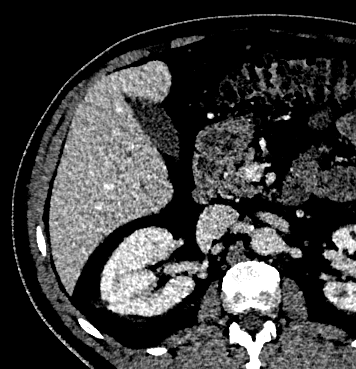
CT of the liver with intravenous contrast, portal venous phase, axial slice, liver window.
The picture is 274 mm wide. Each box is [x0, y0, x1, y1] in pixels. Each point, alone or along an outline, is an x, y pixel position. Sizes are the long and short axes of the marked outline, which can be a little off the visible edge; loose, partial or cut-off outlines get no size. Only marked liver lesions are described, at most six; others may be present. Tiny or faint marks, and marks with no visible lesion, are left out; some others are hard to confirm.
Description: Hypoattenuating lesion in the right liver lobe, about 5 mm. At this size it is too small to characterize. Location on the image: [125, 151, 131, 156].
Impression: Hypoattenuating lesion in the right liver lobe, 5 mm on this slice.